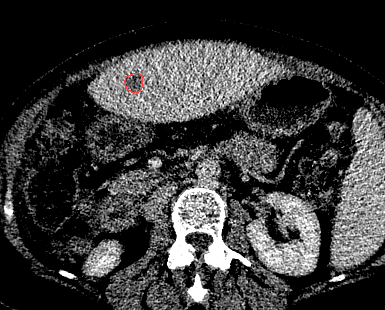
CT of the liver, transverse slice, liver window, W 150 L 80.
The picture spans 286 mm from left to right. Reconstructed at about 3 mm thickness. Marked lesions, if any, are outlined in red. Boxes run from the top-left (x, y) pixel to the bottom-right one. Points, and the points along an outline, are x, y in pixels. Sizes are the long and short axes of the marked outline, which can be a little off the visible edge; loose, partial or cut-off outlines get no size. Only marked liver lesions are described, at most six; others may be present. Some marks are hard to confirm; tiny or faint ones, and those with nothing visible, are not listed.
FINDINGS: There is a rounded hypoattenuating lesion in the liver, measuring about 1.4 x 1.3 cm. Its attenuation is about 55 HU; the adjacent liver is about 95 HU.
Summary: Rounded hypoattenuating lesion in the liver, 1.4 cm on this slice.